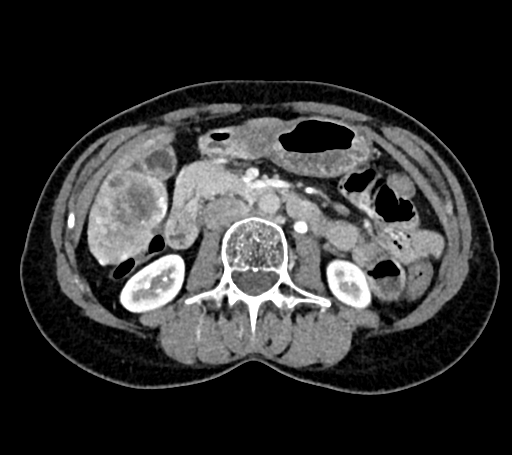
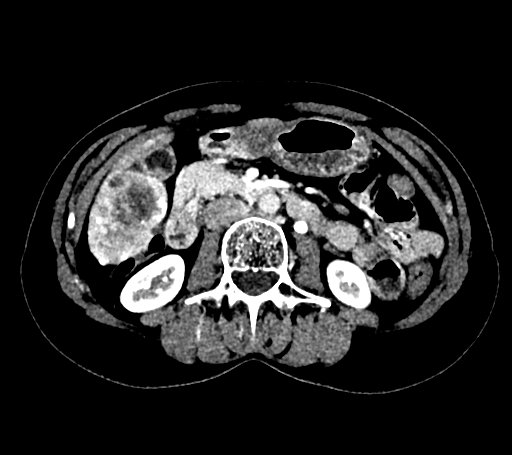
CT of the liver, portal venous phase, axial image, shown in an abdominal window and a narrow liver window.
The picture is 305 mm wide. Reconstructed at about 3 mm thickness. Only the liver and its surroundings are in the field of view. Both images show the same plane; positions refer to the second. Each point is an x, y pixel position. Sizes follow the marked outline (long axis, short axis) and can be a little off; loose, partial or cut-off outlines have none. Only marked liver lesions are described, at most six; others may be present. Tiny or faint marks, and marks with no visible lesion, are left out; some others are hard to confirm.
Description: This slice shows a mass with heterogeneous contrast enhancement in the right hepatic lobe. Its values run from about 40 to 145 HU. Location on the image: (132, 204).
Impression: Mass with heterogeneous contrast enhancement in the right hepatic lobe on this slice.